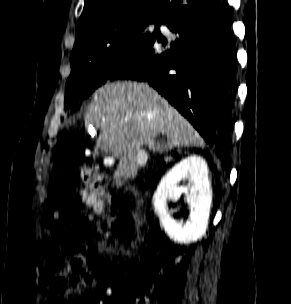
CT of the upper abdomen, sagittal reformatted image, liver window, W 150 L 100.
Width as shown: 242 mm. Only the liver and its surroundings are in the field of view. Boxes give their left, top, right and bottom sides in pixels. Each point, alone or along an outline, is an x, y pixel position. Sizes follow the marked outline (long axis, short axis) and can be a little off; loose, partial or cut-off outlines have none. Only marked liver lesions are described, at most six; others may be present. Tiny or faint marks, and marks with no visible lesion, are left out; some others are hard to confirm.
On this image: This plane shows a hypoattenuating focal lesion in the right lobe, about 13 by 11 mm. It measures about 60 HU against about 105 HU in the liver around it. Outline: (158, 133) (164, 133) (165, 135) (167, 135) (166, 144) (164, 144) (163, 146) (156, 146) (155, 144) (154, 137).
Conclusion: Hypoattenuating focal lesion in the right lobe, 1.3 cm on this plane.